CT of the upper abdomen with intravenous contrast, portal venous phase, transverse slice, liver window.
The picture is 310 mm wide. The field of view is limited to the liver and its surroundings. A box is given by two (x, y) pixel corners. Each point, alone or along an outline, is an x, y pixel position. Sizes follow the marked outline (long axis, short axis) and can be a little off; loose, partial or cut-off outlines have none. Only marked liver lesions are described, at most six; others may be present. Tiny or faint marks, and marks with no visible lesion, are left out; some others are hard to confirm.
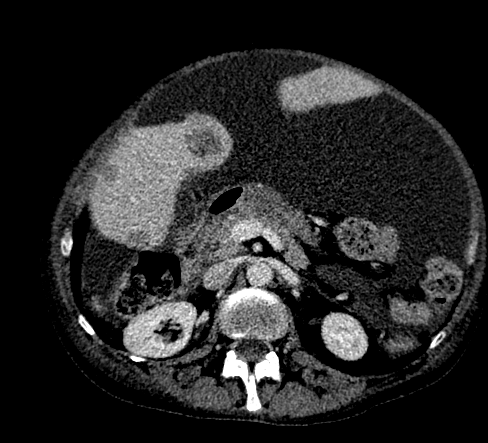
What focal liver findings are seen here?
This slice shows three marked liver lesions. (1) Hypoattenuating lesion, mainly in the left lobe, at (204, 144). It is larger on the slices above. (2) 1.4 x 1.0 cm ovoid hypoattenuating lesion in the right lobe, within (128, 232)-(148, 247). (3) Hypoattenuating lesion, 1.1 x 1.0 cm, in the right liver lobe, within (101, 165)-(116, 181).
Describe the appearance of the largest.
Lesion 1 measures about 65 HU against about 100 HU in the liver around it.